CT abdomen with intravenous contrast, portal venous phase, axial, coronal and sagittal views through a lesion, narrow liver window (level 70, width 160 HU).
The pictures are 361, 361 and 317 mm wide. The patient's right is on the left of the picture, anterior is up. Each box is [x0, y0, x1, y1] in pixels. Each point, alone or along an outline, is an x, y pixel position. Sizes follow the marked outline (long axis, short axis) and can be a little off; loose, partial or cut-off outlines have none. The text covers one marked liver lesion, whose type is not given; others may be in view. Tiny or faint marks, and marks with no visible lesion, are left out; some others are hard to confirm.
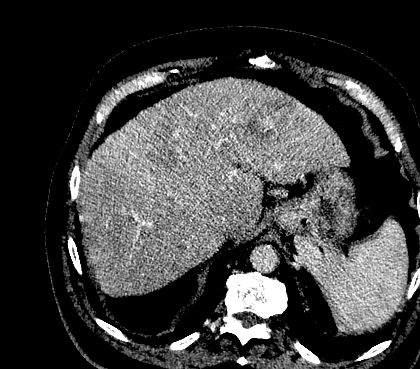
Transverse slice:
There is a hypoattenuating focal lesion in the liver. It is hypoattenuating to the liver parenchyma by about 20 HU (70 versus 90 HU). Position: (166, 125).
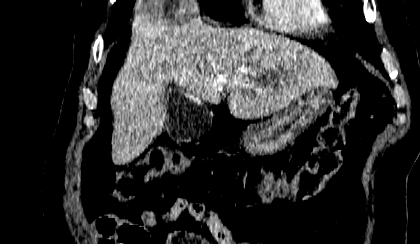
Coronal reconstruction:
It lies at (165, 66).
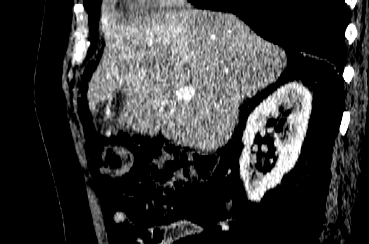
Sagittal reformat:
Location on the image: (125, 66).
Conclusion: Hypoattenuating focal lesion in the liver.